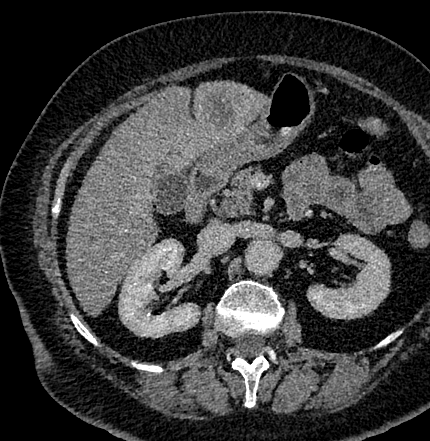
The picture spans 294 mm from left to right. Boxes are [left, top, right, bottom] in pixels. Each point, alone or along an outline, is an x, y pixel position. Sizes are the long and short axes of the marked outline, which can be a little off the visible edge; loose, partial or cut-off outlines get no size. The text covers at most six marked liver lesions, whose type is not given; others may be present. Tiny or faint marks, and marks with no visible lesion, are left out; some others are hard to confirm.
Abdominal CT, transverse slice, abdominal window (level 60, width 360 HU).
FINDINGS: This slice shows two marked liver lesions. (1) Hypoattenuating lesion in the left liver lobe, at (220, 106). It is larger on the slices above. (2) Hypoattenuating focal lesion, in the liver, at (159, 169). This slice passes near its lower end. Lesion 1 measures about 40 HU against about 70 HU in the liver around it.
Summary: Two liver lesions on this slice.